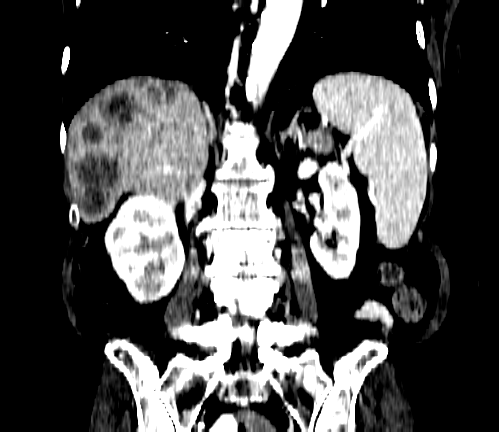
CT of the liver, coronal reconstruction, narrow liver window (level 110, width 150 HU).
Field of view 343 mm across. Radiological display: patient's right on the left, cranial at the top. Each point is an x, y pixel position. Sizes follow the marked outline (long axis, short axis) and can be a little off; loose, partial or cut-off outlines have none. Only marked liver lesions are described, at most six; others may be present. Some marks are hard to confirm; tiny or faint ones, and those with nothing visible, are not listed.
On this image: This plane shows four marked areas, which belong to three liver lesions. (1) 48 x 30 mm hypoattenuating mass in the right hepatic lobe, at (96, 176). (2a) Hypoattenuating part in the right liver lobe, at (117, 110). Only its margin lies in this plane. (3) Hypoattenuating lesion, 16 x 13 mm, in the right liver lobe, at (92, 135). (2b) Hypoattenuating part in the right liver lobe, at (156, 93). This plane passes near its edge. Lesion 1's attenuation is about 75 HU; the adjacent liver is about 125 HU.
Conclusion: Multiple liver lesions in the right lobe, up to 4.8 cm here. All are hypoattenuating to the liver.